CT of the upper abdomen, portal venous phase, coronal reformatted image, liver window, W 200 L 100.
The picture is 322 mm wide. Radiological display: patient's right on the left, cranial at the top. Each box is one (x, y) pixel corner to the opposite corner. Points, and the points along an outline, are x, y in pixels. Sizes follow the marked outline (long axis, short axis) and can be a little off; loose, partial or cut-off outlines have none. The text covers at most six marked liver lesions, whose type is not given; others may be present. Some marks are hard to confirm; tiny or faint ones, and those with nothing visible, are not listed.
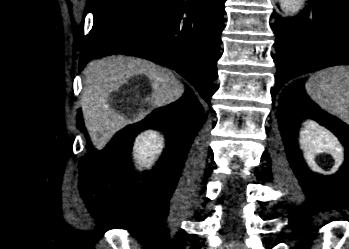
{"findings": "A hypoattenuating, poorly enhancing lesion is seen in the right liver lobe; it measures about 4.4 x 3.5 cm on this plane.", "appearance": "It measures about 40 HU against about 100 HU in the liver around it.", "position": "Its bounding box is (108, 75) to (152, 119).", "impression": "Hypoattenuating, poorly enhancing lesion in the right liver lobe, up to 4.4 cm here."}